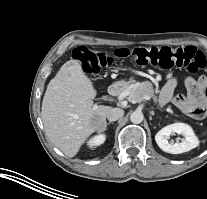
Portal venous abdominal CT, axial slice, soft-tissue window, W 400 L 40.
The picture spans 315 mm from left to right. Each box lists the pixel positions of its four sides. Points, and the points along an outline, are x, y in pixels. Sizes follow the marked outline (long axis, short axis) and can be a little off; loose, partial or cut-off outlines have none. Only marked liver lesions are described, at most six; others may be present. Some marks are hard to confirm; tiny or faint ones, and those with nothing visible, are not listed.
Three marked liver lesions are seen on this slice. (1) 2.7 x 2.3 cm hypoattenuating lesion in the right liver lobe, outline (94, 113) (97, 113) (101, 116) (102, 119) (104, 121) (104, 127) (103, 128) (101, 128) (100, 129) (95, 129) (94, 128) (90, 127) (89, 125) (89, 120). (2) Hypoattenuating focal lesion, in the right hepatic lobe, anteriorly, at (70, 64). (3) Hypoattenuating lesion, in the right hepatic lobe, toward the front, at (68, 75). Lesion 1 measures about 75 HU against about 110 HU in the liver around it.